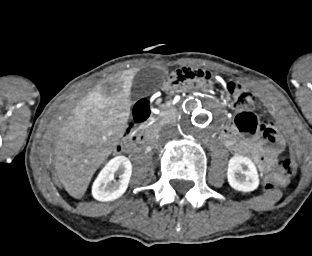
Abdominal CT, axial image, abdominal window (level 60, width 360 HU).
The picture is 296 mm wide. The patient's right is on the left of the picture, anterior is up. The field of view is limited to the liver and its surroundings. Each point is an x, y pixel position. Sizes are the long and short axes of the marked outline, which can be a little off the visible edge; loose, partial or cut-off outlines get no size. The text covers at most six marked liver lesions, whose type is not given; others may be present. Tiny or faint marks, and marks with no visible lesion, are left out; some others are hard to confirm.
This slice shows a hypoattenuating lesion mostly in the right hepatic lobe, about 2.2 x 1.8 cm. It measures about 65 HU against about 105 HU in the liver around it.